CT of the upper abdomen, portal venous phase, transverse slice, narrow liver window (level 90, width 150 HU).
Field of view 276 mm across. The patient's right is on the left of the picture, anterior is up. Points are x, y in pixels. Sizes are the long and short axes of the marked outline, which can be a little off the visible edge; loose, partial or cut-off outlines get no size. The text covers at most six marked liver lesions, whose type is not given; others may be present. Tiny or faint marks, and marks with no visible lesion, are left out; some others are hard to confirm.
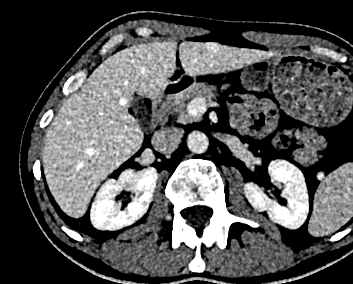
Description: This slice shows an oval hyperattenuating focal lesion in the left liver lobe, about 12 by 8 mm. It measures about 140 HU against about 115 HU in the liver around it. Position: (213, 46).
Conclusion: Oval hyperattenuating focal lesion in the left liver lobe, 1.2 cm on this slice.